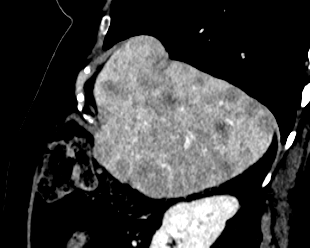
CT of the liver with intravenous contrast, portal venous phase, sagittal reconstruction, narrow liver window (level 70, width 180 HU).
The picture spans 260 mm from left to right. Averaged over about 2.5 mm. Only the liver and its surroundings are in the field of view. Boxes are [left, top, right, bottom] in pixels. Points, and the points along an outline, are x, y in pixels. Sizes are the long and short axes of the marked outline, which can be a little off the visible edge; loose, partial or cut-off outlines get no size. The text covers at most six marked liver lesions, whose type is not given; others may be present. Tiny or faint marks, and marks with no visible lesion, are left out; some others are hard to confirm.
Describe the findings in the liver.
There are at least nine marked areas on this plane; they are parts of at least five liver lesions. (1) Lobulated hypoattenuating lesion, 4.5 x 2.6 cm overall, in the right lobe, within [114, 160, 164, 193]. (2a) Faintly hypoattenuating part, in the liver, at (112, 93). (2b) Hypoattenuating part in the right hepatic lobe, posteriorly, at (222, 125). (2c) Hypoattenuating part, 3.2 x 1.6 cm, in the right lobe, toward the back, subcapsular, within [244, 101, 273, 132]. (3) Hypoattenuating lesion, in the right liver lobe, toward the back, at (224, 168). (2d) Faintly hypoattenuating part in the right lobe, anteriorly, at (103, 151).
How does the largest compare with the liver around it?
Lesion 1 is hypoattenuating to the liver parenchyma by about 25 HU (75 versus 100 HU). It may consist of adjoining lesions.